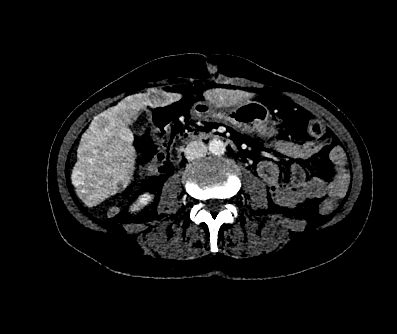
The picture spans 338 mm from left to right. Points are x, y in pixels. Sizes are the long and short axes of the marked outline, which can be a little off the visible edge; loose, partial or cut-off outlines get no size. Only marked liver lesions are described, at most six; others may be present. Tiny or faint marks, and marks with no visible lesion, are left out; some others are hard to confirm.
Portal venous CT of the liver, axial image, narrow liver window (level 90, width 160 HU).
This slice shows a hypoattenuating lesion in the liver. This slice passes near its lower end. It is hypoattenuating to the liver parenchyma by about 20 HU (80 versus 100 HU). It lies at (157, 97).